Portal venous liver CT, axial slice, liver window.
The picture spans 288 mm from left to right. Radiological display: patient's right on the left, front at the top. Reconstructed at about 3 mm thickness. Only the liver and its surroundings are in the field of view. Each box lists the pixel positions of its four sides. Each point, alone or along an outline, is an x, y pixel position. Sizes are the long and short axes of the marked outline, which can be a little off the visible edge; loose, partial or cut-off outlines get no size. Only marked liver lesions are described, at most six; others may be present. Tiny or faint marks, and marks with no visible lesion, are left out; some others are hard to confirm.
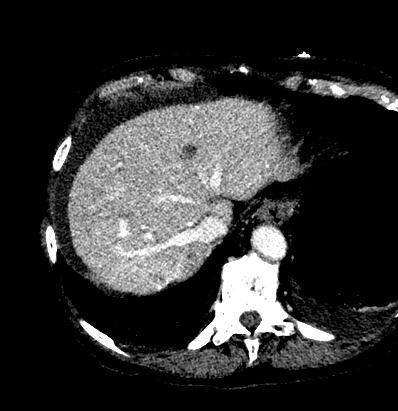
On this image: There is a hypoattenuating lesion in the liver, measuring about 0.9 cm. It is too small to characterize. Position: left=184, top=144, right=196, bottom=155.
Summary: Hypoattenuating lesion, 9 mm, in the liver.